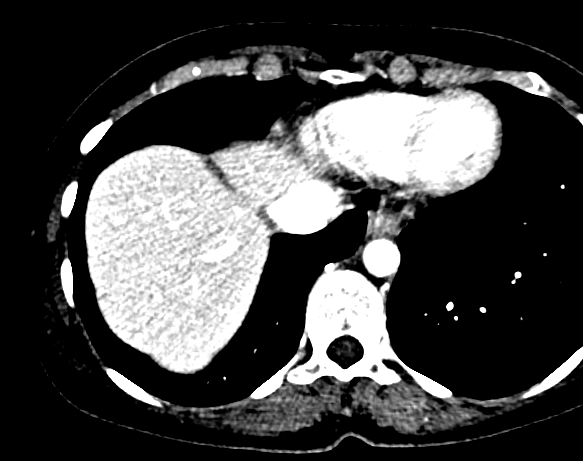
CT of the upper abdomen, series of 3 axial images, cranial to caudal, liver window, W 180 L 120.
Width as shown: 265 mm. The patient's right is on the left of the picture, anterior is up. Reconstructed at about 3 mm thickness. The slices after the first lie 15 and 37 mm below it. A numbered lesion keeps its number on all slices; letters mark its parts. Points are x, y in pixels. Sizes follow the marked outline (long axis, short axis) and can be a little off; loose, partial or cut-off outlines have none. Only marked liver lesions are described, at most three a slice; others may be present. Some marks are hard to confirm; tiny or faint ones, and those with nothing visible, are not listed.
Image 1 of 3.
No focal liver lesion is marked on this slice. Liver attenuation is about 190 HU.
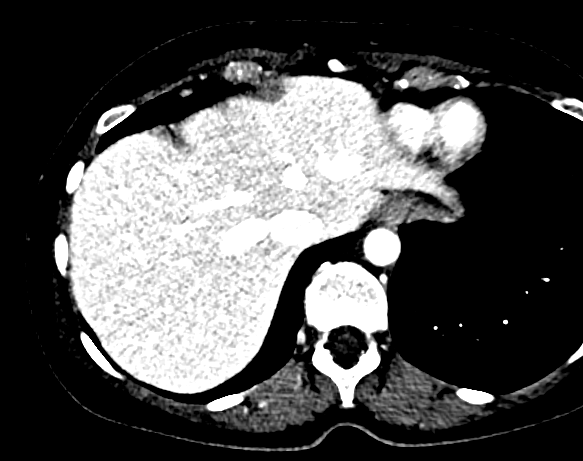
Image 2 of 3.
No marked lesion here. Liver attenuation is about 200 HU.
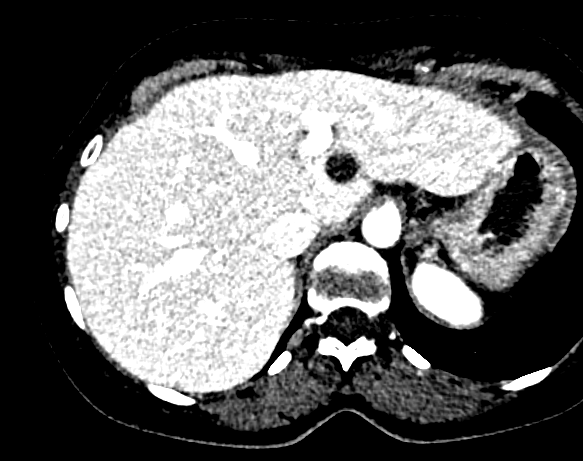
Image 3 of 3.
(1) This slice shows a rounded hypoattenuating focal lesion in the liver, about 1.5 x 1.4 cm. It is hypoattenuating to the liver parenchyma by about 160 HU (40 versus 200 HU). Its margin is well defined.
Conclusion: These slices show one marked liver lesion. It spans 15 mm transverse, 14 mm anteroposterior and 16 mm craniocaudal, volume about 1.9 mL.